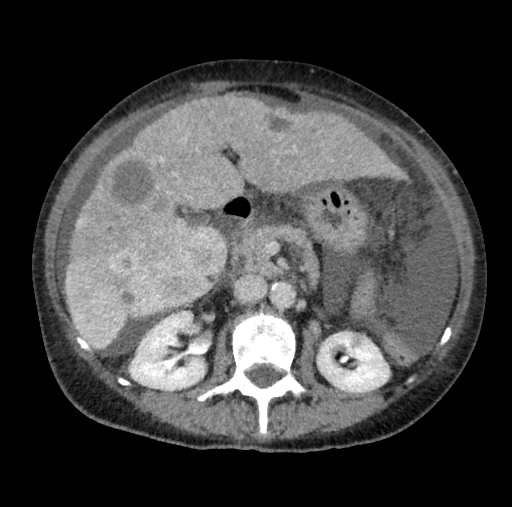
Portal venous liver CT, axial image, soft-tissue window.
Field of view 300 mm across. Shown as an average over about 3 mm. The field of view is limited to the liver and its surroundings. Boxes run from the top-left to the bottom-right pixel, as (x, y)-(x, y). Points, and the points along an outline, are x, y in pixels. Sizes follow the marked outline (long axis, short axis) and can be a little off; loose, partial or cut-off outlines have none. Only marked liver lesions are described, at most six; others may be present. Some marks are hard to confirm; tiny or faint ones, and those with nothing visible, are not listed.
FINDINGS: This slice shows six marked liver lesions. (1) Hypoattenuating, poorly enhancing lesion, 28 by 27 mm, mostly in the right hepatic lobe, within (106, 159)-(153, 205). (2) Focal lesion, in the liver, at (206, 253). (3) 12 by 9 mm hypoattenuating lesion in the left hepatic lobe, within (269, 116)-(288, 131). (4) Hypoattenuating lesion in the right lobe, at (177, 289). It is larger on the slices above. (5) 8 mm hypoattenuating focal lesion in the right lobe, within (122, 292)-(133, 304). (6) Hypoattenuating lesion in the right hepatic lobe, at (127, 262). At this size, lesion 5 is too small to characterize. Lesion 1's attenuation is about 40 HU; the adjacent liver is about 90 HU.
Summary: Multiple liver lesions in both lobes.